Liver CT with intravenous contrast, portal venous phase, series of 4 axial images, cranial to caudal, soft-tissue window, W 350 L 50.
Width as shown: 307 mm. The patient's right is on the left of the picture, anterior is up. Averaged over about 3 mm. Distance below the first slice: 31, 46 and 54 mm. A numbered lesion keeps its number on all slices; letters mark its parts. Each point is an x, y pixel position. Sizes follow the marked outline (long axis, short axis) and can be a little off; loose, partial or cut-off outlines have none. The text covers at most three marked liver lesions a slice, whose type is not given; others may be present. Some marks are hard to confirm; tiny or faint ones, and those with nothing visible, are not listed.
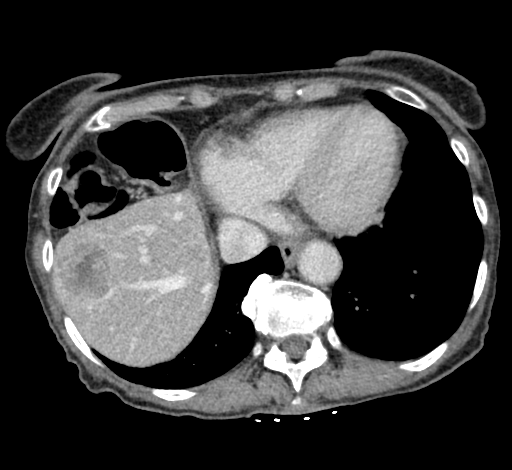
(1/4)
(1) Rounded hypoattenuating lesion in the right hepatic lobe, about 34 by 32 mm. It is hypoattenuating to the liver parenchyma by about 35 HU (75 versus 110 HU). It shows heterogeneous contrast enhancement, from about 40 to 105 HU.
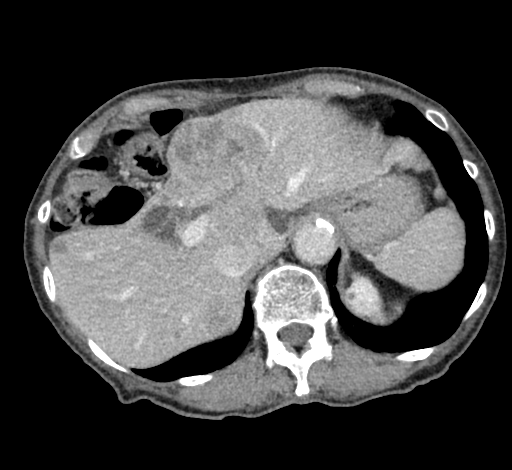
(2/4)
Four marked liver lesions are seen on this slice. (2) 56 by 43 mm oval slightly hypoattenuating mass in the liver, at (209, 152). (3) Hypoattenuating focal lesion mainly in the right lobe, at (218, 314). This slice passes near its upper end. (4) Hypoattenuating focal lesion, 16 by 12 mm, in the liver, at (276, 219). Lesion 2 measures about 90 HU against about 105 HU in the liver around it. It shows heterogeneous contrast enhancement, from about 55 to 110 HU.
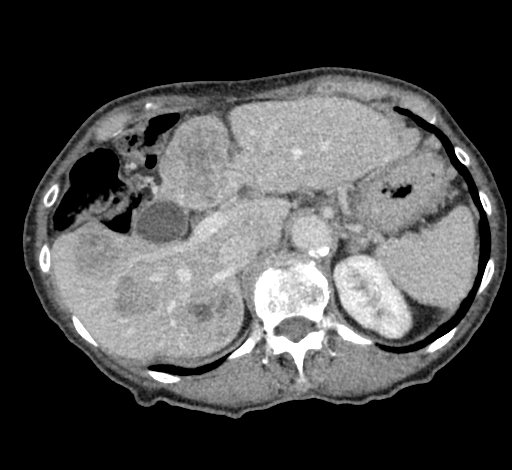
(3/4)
There are four marked areas on this slice; they are parts of three liver lesions. (2) Oval hypoattenuating mass lesion, 49 by 35 mm, in the liver, at (197, 164). (3) Hypoattenuating mass lesion mainly in the right lobe, at (217, 311). (5a) Round hypoattenuating part, 30 by 27 mm, in the right hepatic lobe, at (95, 254). Lesion 2 is hypoattenuating to the liver parenchyma by about 25 HU (85 versus 110 HU).
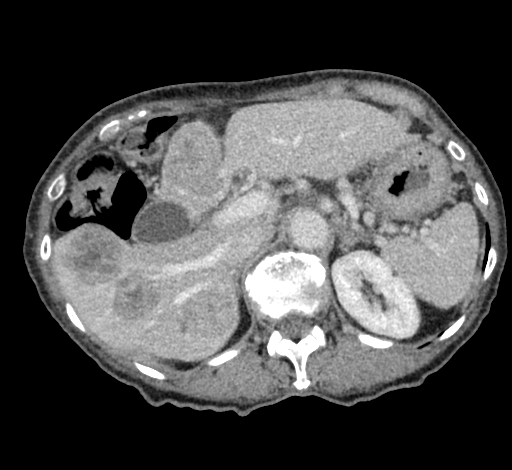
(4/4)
Three marked liver lesions are seen on this slice. (5) Lobulated hypoattenuating mass in the right lobe, 65 by 33 mm overall, at (94, 255). (2) 43 by 33 mm mildly hypoattenuating lesion in the liver, at (194, 165). (3) Slightly hypoattenuating mass lesion mainly in the right lobe, at (211, 312). Lesion 5's attenuation is about 70 HU; the adjacent liver is about 115 HU. It enhances only in part, measuring from about 35 to 100 HU.
Impression: These slices show six marked liver lesions. The largest by volume spans 61 mm transverse, 50 mm anteroposterior and 57 mm craniocaudal, volume about 64 mL.